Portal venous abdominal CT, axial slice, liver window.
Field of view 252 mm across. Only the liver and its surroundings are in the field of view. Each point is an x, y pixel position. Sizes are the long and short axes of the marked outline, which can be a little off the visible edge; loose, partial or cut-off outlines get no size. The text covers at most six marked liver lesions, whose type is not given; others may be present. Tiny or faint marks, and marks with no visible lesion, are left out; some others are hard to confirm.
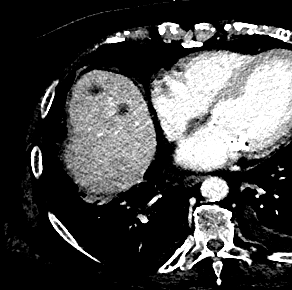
Findings: Two focal liver lesions are marked on this slice. (1) Hypoattenuating focal lesion, 14 by 11 mm, in the right lobe, anteriorly, at (95, 89). (2) Round poorly enhancing, hypoattenuating focal lesion, 12 by 11 mm, in the right liver lobe, at (123, 109). Lesion 1's attenuation is about 40 HU; the adjacent liver is about 105 HU.
Impression: Multiple liver lesions in the right lobe, up to 1.4 cm here.